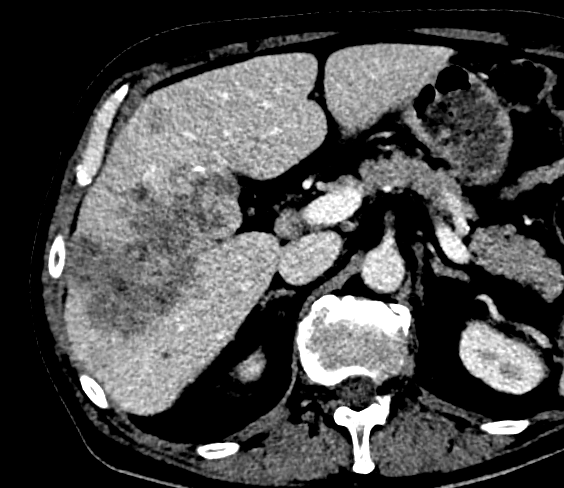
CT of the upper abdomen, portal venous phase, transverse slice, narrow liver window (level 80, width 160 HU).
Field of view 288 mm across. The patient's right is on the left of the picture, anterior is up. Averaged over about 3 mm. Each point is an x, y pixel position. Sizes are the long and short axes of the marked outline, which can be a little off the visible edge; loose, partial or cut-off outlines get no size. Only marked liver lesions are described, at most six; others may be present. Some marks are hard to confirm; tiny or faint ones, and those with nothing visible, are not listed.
On this image: Three focal liver lesions are marked on this slice. (1) Lobulated hypoattenuating mass, 105 x 61 mm overall, in the right lobe, at (127, 282). (2) Hypoattenuating lesion, in the right hepatic lobe, anteriorly, at (156, 120). It is larger on the slices above. (3) Hypoattenuating focal lesion, 3 mm, in the right liver lobe, toward the back, at (165, 355). Lesion 3 is too small to characterize. Lesion 1's attenuation is about 70 HU; the adjacent liver is about 105 HU. It shows heterogeneous contrast enhancement, from about 45 to 100 HU. Its outline is notched, as when neighboring lesions touch.
Conclusion: Three liver lesions in the right lobe, the largest 10.5 cm on this slice. All are hypoattenuating to the liver.